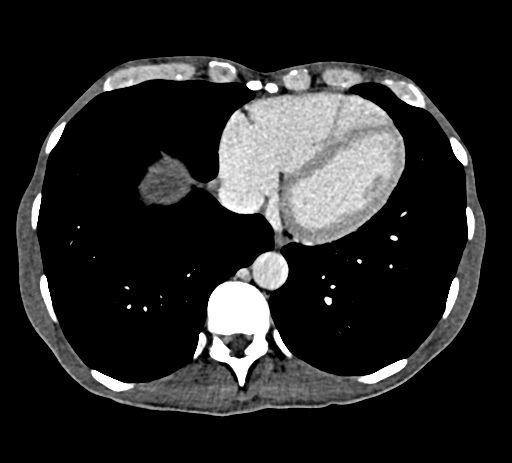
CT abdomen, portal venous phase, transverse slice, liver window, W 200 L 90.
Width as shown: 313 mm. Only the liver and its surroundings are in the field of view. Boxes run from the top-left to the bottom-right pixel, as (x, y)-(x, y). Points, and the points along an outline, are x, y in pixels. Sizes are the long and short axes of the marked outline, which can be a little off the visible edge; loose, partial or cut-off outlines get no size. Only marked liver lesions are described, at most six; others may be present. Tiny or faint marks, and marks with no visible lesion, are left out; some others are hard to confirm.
On this image: A poorly enhancing, hypoattenuating lesion is seen in the liver. This slice passes near its upper end. It is hypoattenuating to the liver parenchyma by about 80 HU (60 versus 140 HU). Position: (169, 178).
IMPRESSION: Poorly enhancing, hypoattenuating lesion in the liver on this slice.